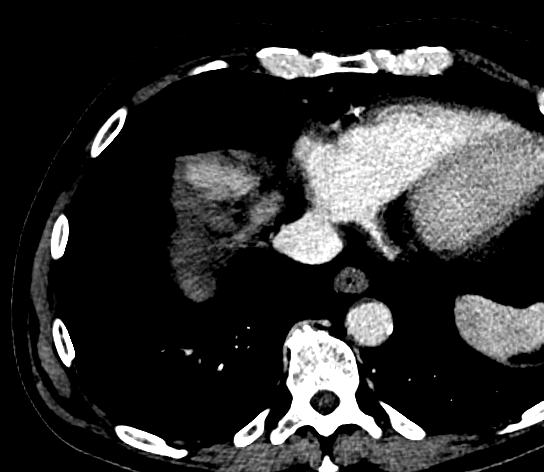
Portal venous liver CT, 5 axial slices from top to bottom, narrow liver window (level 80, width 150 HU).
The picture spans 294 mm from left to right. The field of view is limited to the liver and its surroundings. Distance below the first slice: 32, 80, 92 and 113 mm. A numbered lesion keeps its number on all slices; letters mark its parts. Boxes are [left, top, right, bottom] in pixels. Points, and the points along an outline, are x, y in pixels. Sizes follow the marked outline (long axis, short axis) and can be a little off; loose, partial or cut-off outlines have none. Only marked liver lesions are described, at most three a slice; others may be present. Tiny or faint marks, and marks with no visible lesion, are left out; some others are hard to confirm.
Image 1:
(1) Lobulated mass mostly in the right hepatic lobe. This slice passes near its upper end. Its outline is notched, as when neighboring lesions touch. Location on the image: (210, 230).
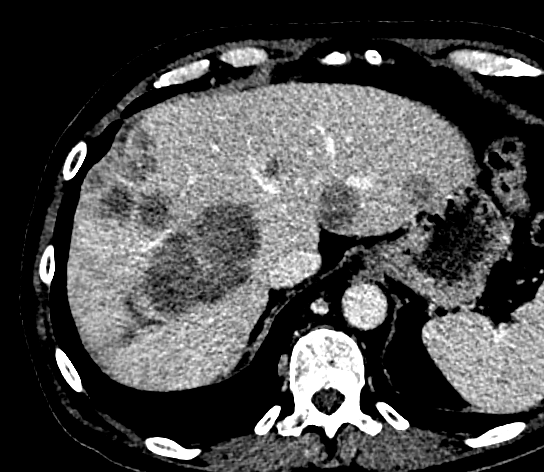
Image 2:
Five marked liver lesions are seen on this slice. (1) 7.7 x 4.7 cm ovoid poorly enhancing, hypoattenuating mass mostly in the right hepatic lobe, within [140, 202, 260, 316]. (2) Hypoattenuating lesion, in the right hepatic lobe, at (116, 202). This slice passes near its upper end. (3) Hypoattenuating focal lesion, 2.7 x 2.2 cm, mostly in the left hepatic lobe, within [319, 183, 359, 231]. Lesion 1 measures about 55 HU against about 100 HU in the liver around it.
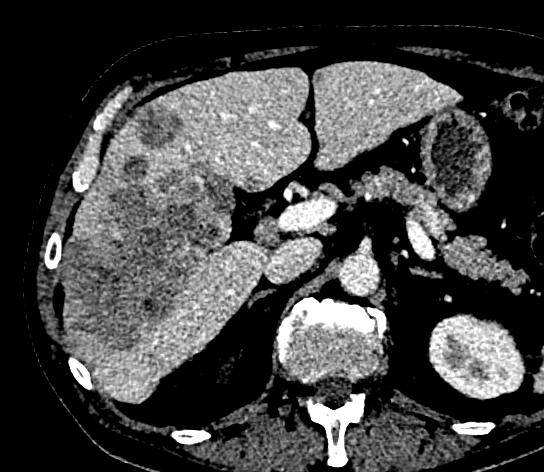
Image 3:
This slice shows at least two marked areas that join into one lesion outside it. (2a) 11.7 x 6.6 cm hypoattenuating part in the right lobe, within [61, 157, 233, 351]. (2b) 2.5 x 2.4 cm round hypoattenuating part mainly in the right lobe, within [137, 105, 181, 148]. Part 2a measures about 70 HU against about 100 HU in the liver around it.
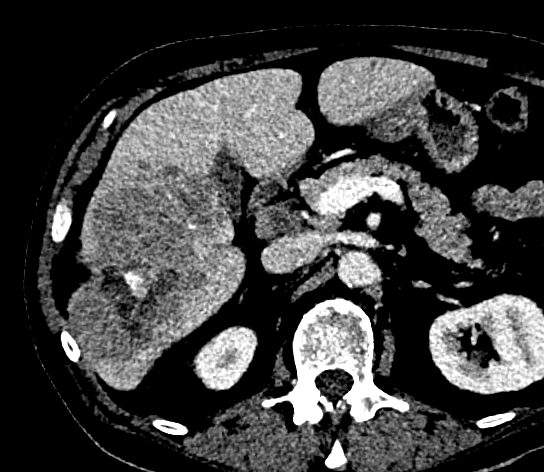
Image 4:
(2) There is a hypoattenuating mass in the right liver lobe, measuring about 11.9 x 7.4 cm. It is hypoattenuating to the liver parenchyma by about 25 HU (70 versus 95 HU). It enhances only in part, measuring from about 35 to 95 HU. It lies within [70, 163, 227, 362].
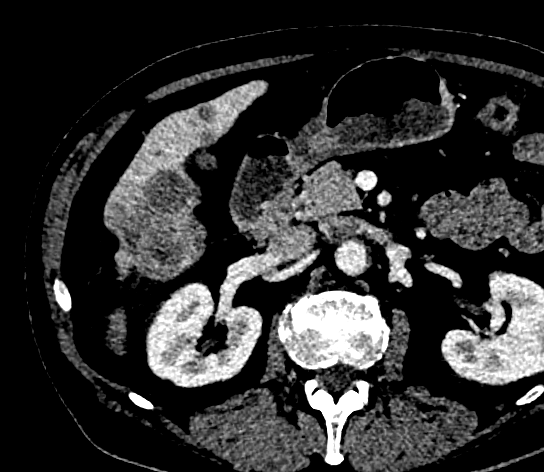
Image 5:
There are three marked areas on this slice; they are parts of two liver lesions. (2a) Part, 6.0 x 5.4 cm, in the right liver lobe, within [106, 169, 203, 278]. (2b) Part in the right hepatic lobe, toward the back, subcapsular, at (115, 334). (4) Rounded hypoattenuating focal lesion, 1.0 x 1.0 cm, in the liver, abutting the liver capsule, within [197, 104, 215, 122]. Part 2a is partially enhancing, ranging from about 35 to 90 HU.
Summary: Six marked liver lesions are seen on these slices in both lobes.